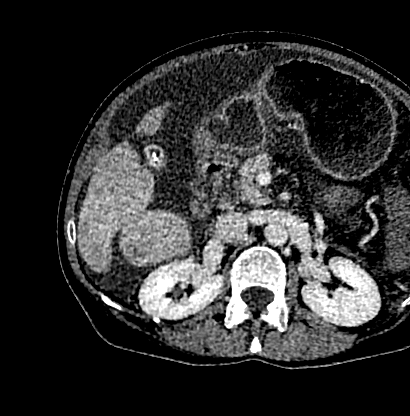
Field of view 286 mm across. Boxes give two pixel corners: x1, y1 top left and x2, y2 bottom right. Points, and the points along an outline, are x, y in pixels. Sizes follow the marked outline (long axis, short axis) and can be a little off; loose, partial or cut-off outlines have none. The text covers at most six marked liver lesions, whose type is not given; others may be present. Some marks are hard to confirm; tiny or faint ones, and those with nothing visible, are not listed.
Portal venous liver CT, transverse slice, narrow liver window (level 80, width 200 HU).
Description: There is a poorly enhancing, hypoattenuating lesion in the right lobe. It measures about 60 HU against about 95 HU in the liver around it. Position: (137, 253).
IMPRESSION: Poorly enhancing, hypoattenuating lesion in the right lobe.